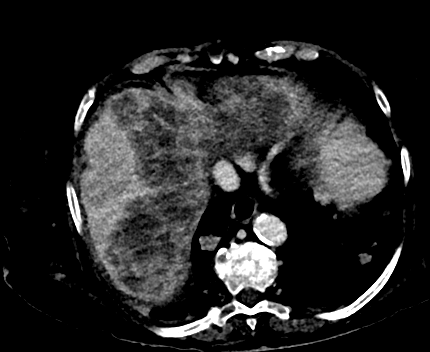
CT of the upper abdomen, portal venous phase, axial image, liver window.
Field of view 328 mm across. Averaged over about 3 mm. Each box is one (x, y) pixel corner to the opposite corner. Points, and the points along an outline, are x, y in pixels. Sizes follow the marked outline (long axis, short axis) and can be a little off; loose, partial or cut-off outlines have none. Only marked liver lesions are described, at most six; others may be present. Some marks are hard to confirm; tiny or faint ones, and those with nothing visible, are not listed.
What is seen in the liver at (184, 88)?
Hypoattenuating lesion in the liver. Its attenuation is about 70 HU; the adjacent liver is about 110 HU.
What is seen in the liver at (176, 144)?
Hypoattenuating lesion in the liver, about 192 x 97 mm overall. Its attenuation is about 60 HU; the adjacent liver is about 105 HU. It is partially enhancing, ranging from about 30 to 90 HU. It could be a cluster of lesions or two adjacent lesions that have merged.